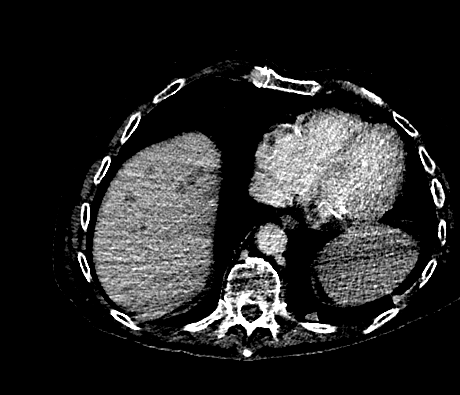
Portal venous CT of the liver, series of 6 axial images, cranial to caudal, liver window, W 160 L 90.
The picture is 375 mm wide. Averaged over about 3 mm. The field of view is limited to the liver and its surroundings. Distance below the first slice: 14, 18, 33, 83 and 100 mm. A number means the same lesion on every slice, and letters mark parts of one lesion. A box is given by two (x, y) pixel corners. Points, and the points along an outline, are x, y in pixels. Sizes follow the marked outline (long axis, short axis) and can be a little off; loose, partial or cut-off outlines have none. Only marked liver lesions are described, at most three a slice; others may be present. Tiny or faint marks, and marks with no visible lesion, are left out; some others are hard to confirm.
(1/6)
Three marked liver lesions are seen on this slice. (1) Hypoattenuating lesion in the liver, at (193, 178). (2) 9 mm hypoattenuating focal lesion in the right lobe, within (146, 165)-(155, 175). (3) 10 x 7 mm hypoattenuating lesion in the right lobe, within (125, 193)-(136, 202). Lesion 1 is hypoattenuating to the liver parenchyma by about 30 HU (65 versus 95 HU). Its outline is notched, as when neighboring lesions touch.
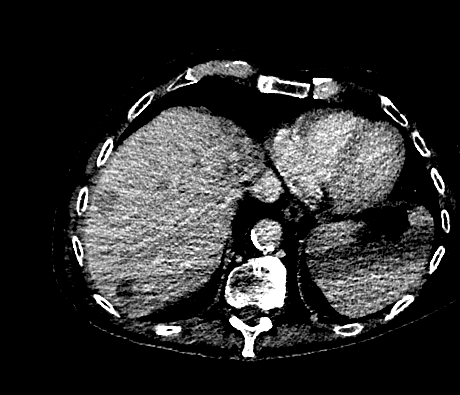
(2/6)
This slice shows four marked liver lesions. (4) Lobulated hypoattenuating lesion in the left hepatic lobe, at (247, 156). This slice passes near its upper end. (5) Round hypoattenuating focal lesion, 20 x 17 mm, in the right liver lobe, within (94, 190)-(117, 210). (6) Rounded hypoattenuating, poorly enhancing lesion, 18 x 16 mm, in the right lobe, toward the back, within (117, 280)-(136, 299). Lesion 4's attenuation is about 70 HU; the adjacent liver is about 95 HU. It could be a cluster of lesions or two adjacent lesions that have merged.
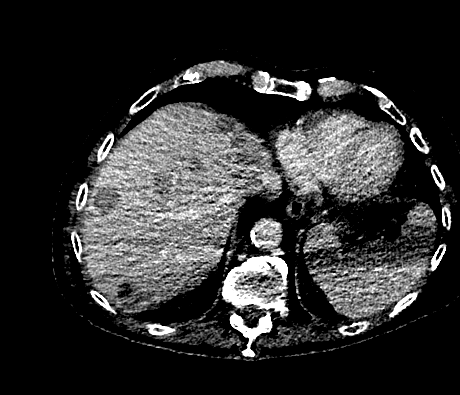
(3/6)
This slice shows four marked liver lesions. (4) Hypoattenuating mass lesion, in the left lobe, at (244, 146). (5) 23 x 20 mm round hypoattenuating lesion in the right hepatic lobe, within (92, 189)-(118, 212). (7) 18 x 14 mm ovoid hypoattenuating lesion in the right hepatic lobe, within (154, 173)-(171, 194). Lesion 4's attenuation is about 75 HU; the adjacent liver is about 100 HU. Its outline is notched, as when neighboring lesions touch.
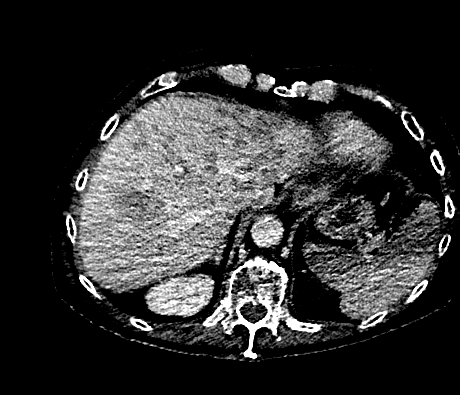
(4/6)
Two marked liver lesions are seen on this slice. (4) Large hypoattenuating lesion, in the left lobe, at (255, 135). (8) Hypoattenuating lesion, in the right liver lobe, at (136, 199). This slice passes near its upper end. Lesion 4's attenuation is about 85 HU; the adjacent liver is about 105 HU. Its outline is notched, as when neighboring lesions touch.
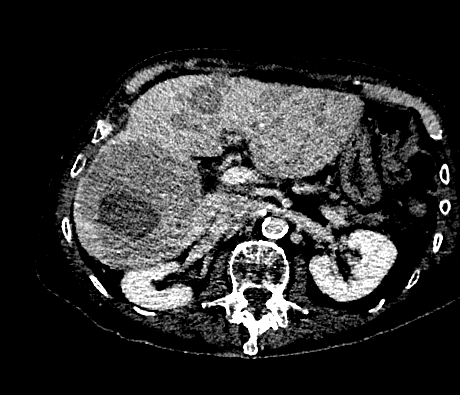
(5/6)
This slice shows at least three marked liver lesions. (8) 101 x 96 mm hypoattenuating mass mainly in the right lobe, within (79, 141)-(196, 257). (9) Hypoattenuating mass, 56 x 28 mm overall, in the liver, within (171, 82)-(228, 129). (10) Hypoattenuating lesion in the left lobe, at (320, 121). This slice passes near its upper end. Lesion 8 measures about 80 HU against about 110 HU in the liver around it. It shows heterogeneous contrast enhancement, from about 40 to 110 HU.
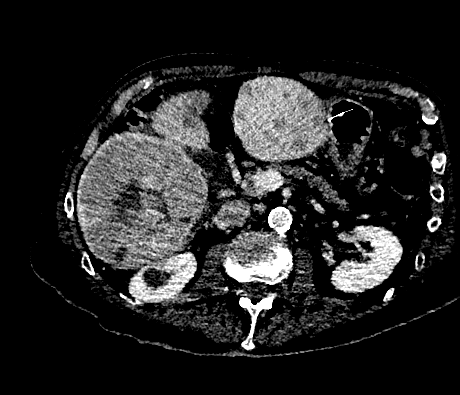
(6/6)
At least three marked liver lesions are seen on this slice. (8) 109 x 102 mm rounded hypoattenuating mass lesion mostly in the right hepatic lobe, within (81, 133)-(201, 260). (9) 32 x 14 mm hypoattenuating mass lesion in the liver, within (182, 94)-(208, 128). (11) Hypoattenuating lesion in the left lobe, at (278, 123). Lesion 8's attenuation is about 85 HU; the adjacent liver is about 110 HU. It shows heterogeneous contrast enhancement, from about 40 to 115 HU.
Impression: The scan holds more than 15 marked liver lesions in both lobes.